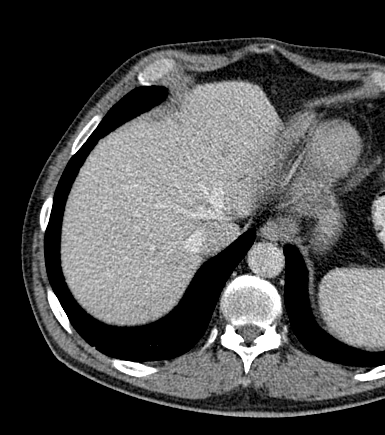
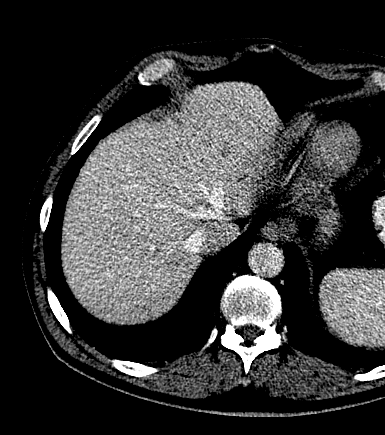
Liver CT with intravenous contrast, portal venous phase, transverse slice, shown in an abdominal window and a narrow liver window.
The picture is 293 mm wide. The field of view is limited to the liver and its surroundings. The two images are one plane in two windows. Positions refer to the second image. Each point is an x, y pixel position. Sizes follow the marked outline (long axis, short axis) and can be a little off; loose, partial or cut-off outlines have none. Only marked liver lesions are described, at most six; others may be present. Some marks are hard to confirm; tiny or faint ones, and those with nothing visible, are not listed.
This slice shows a hypoattenuating focal lesion in the left hepatic lobe. Position: (223, 153).